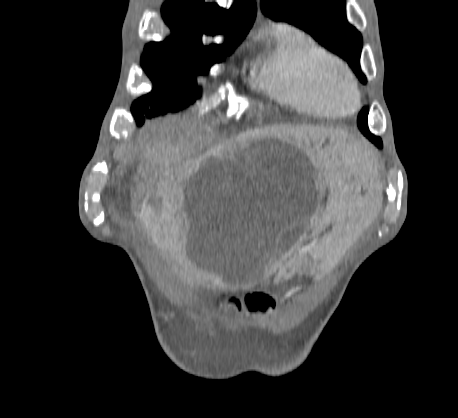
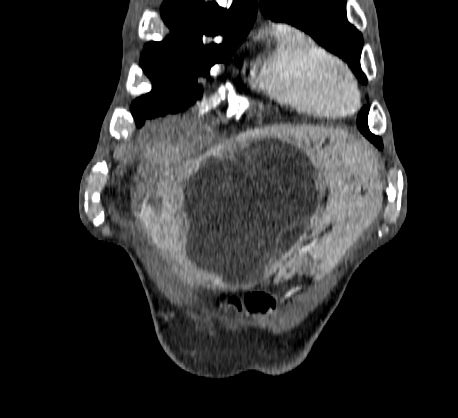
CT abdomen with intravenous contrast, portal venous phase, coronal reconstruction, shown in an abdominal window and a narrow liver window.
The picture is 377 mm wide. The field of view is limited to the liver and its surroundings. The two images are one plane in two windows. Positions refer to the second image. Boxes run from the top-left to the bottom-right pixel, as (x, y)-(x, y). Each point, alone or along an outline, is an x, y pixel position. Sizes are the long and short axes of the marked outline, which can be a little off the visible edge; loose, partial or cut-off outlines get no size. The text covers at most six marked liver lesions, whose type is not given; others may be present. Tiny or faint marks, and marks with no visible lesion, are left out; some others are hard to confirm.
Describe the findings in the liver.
One marked liver lesion appears as two separate parts on this plane. (1a) Large hypoattenuating part, in the left hepatic lobe, at (245, 209). (1b) Hypoattenuating part, in the liver, at (153, 202).
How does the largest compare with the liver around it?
Part 1a's attenuation is about 30 HU; the adjacent liver is about 85 HU.